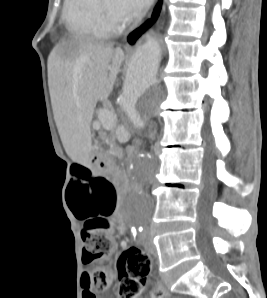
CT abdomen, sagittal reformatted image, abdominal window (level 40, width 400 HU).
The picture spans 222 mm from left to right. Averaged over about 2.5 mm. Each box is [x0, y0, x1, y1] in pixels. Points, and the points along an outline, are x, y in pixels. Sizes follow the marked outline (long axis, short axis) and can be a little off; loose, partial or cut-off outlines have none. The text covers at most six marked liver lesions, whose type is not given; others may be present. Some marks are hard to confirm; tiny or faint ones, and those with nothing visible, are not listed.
Description: This plane shows a hypoattenuating lesion in the left hepatic lobe, about 22 x 19 mm. Its attenuation is about 65 HU; the adjacent liver is about 105 HU. Location on the image: [55, 35, 81, 59].
IMPRESSION: Hypoattenuating lesion in the left hepatic lobe, up to 2.2 cm here.